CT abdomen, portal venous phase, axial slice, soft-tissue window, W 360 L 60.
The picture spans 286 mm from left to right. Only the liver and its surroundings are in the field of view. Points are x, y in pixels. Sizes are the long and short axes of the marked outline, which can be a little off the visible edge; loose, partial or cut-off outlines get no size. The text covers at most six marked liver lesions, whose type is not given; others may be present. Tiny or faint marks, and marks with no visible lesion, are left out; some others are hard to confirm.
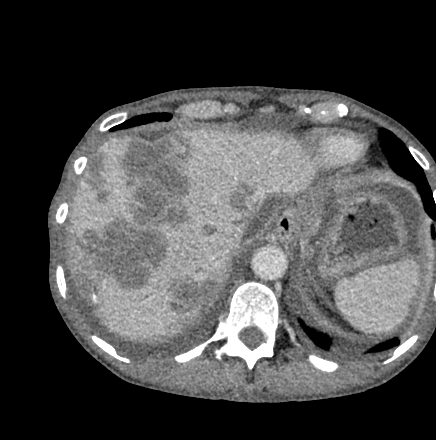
FINDINGS: This slice shows at least five marked areas, which belong to at least four liver lesions. (1a) Large lobulated hypoattenuating part, mostly in the right hepatic lobe, at (128, 250). (1b) 34 x 28 mm hypoattenuating part in the liver, at (190, 296). (2) Lobulated hypoattenuating, poorly enhancing lesion, 31 x 10 mm overall, in the right liver lobe, at (95, 164). (3) 19 x 14 mm oval hypoattenuating focal lesion in the liver, at (240, 200). (4) 7 mm hypoattenuating lesion in the liver, at (209, 230). Part 1a is hypoattenuating to the liver parenchyma by about 60 HU (55 versus 115 HU). It enhances only in part, measuring from about 30 to 90 HU. It may consist of adjoining lesions.
IMPRESSION: Multiple liver lesions. All are hypoattenuating to the liver.